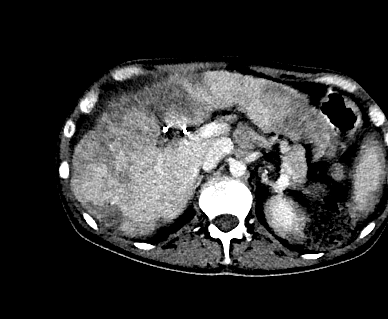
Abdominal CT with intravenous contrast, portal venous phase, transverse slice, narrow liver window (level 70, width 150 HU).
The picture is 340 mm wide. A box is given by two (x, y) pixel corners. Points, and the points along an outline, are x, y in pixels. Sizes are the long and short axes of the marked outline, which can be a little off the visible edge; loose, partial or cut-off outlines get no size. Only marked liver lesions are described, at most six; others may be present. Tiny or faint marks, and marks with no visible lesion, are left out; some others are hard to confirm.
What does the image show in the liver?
There are at least five marked areas on this slice; they are parts of at least four liver lesions. (1a) 5.1 x 3.6 cm oval hypoattenuating part in the liver, within (144, 80)-(201, 121). (1b) Ovoid hypoattenuating, poorly enhancing part, 3.3 x 2.1 cm, in the right lobe, within (89, 202)-(123, 228). (2) Hypoattenuating lesion in the left lobe, at (191, 75). (3) Hypoattenuating focal lesion, 1.2 x 1.0 cm, in the right lobe, within (118, 174)-(130, 184). (4) 0.7 cm hypoattenuating focal lesion in the right liver lobe, within (157, 218)-(164, 225).
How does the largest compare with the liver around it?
Part 1a measures about 55 HU against about 80 HU in the liver around it.